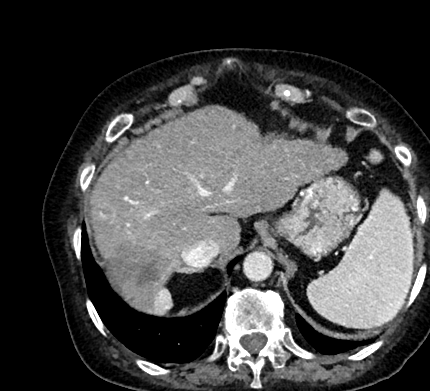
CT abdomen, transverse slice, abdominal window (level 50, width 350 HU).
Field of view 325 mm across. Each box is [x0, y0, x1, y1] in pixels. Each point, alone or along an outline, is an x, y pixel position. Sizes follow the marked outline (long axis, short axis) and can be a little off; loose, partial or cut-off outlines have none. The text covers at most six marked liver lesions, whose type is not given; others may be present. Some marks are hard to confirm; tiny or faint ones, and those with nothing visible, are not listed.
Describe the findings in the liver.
This slice shows at least two marked liver lesions. (1) Rounded hypoattenuating focal lesion, 19 by 16 mm, in the right liver lobe, within [134, 263, 157, 282]. (2) Hyperattenuating lesion, 19 by 14 mm, in the right liver lobe, within [153, 290, 170, 311].
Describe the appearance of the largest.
Lesion 1 is hypoattenuating to the liver parenchyma by about 40 HU (30 versus 70 HU).